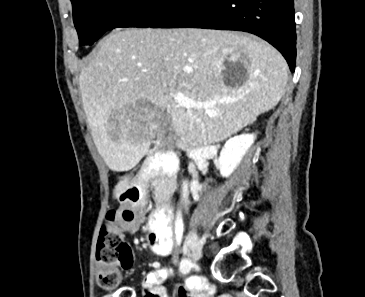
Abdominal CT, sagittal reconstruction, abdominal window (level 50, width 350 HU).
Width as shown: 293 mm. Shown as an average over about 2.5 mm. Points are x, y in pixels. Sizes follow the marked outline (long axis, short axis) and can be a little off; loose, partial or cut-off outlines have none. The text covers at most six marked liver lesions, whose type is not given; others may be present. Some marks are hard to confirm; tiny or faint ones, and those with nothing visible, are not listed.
Findings: Two focal liver lesions are marked on this plane. (1) 6.0 x 3.7 cm hypoattenuating lesion in the liver, at (136, 123). (2) Hypoattenuating lesion in the right lobe, toward the back, at (235, 73). Only its margin lies in this plane. Lesion 1 measures about 95 HU against about 140 HU in the liver around it.
Impression: Multiple liver lesions, up to 6.0 cm here.